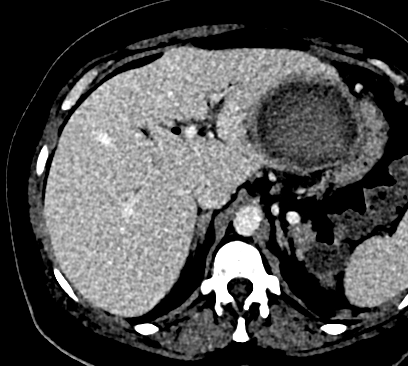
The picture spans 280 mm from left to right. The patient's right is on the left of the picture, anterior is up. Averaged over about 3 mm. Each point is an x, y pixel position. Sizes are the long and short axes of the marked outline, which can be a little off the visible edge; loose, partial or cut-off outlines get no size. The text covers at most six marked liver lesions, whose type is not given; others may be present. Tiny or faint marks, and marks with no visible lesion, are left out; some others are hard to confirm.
CT of the liver, portal venous phase, axial image, liver window.
Description: There is a poorly enhancing, hypoattenuating lesion mostly in the left hepatic lobe, measuring about 78 by 64 mm. Its attenuation is about 55 HU; the adjacent liver is about 105 HU.
Summary: Poorly enhancing, hypoattenuating lesion, 7.8 cm, mostly in the left hepatic lobe.